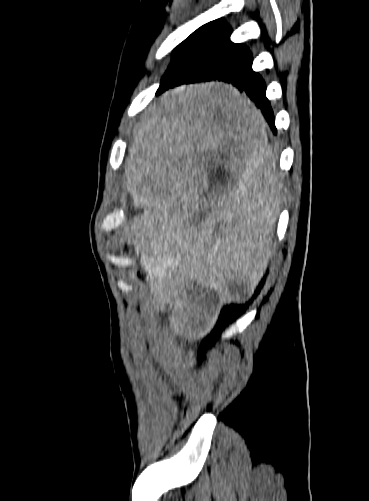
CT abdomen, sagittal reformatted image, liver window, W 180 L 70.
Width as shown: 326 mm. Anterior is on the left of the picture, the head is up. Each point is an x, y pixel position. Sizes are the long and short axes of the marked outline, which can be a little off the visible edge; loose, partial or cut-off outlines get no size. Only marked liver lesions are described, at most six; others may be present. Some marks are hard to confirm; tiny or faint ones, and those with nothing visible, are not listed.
{"findings": "Three focal liver lesions are marked on this plane. (1) Large heterogeneous lesion in the right liver lobe, subcapsular, at (193, 152). (2) Slightly hypoattenuating mass, 48 by 38 mm, in the right liver lobe, at (199, 303). (3) 22 by 18 mm hypoattenuating lesion in the right lobe, toward the back, subcapsular, at (240, 290).", "impression": "Three liver lesions in the right lobe on this plane."}